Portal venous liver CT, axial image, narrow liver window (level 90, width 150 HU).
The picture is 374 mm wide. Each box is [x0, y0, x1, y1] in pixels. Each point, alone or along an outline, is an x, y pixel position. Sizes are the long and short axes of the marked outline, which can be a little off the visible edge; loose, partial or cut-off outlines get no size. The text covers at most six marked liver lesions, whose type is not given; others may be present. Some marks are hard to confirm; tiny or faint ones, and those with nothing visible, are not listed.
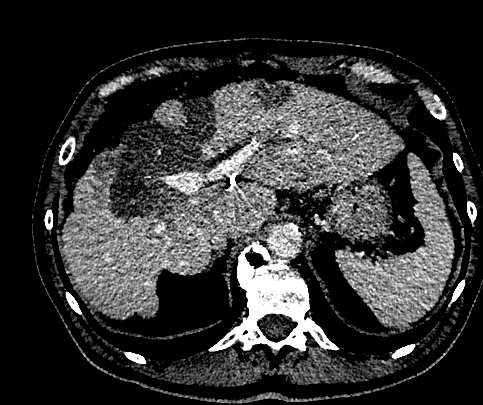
On this image: This slice shows at least two marked liver lesions. (1) Lobulated poorly enhancing, hypoattenuating mass lesion mainly in the right lobe, 112 by 66 mm overall, outline 196,103 210,106 210,128 196,146 195,163 162,177 167,194 167,209 155,210 143,217 126,218 115,214 110,207 107,181 91,172 94,159 118,149 129,130 140,124 158,122 172,128 180,126 185,121 185,107. (2) 29 by 23 mm poorly enhancing, hypoattenuating lesion in the left hepatic lobe, subcapsular, outline 261,80 277,81 289,86 291,93 290,97 282,105 266,109 264,108 260,105 254,94 256,85. Lesion 1 is hypoattenuating to the liver parenchyma by about 50 HU (40 versus 90 HU). It could be a cluster of lesions or two adjacent lesions that have merged.
IMPRESSION: Multiple liver lesions in both lobes, up to 11.2 cm here.